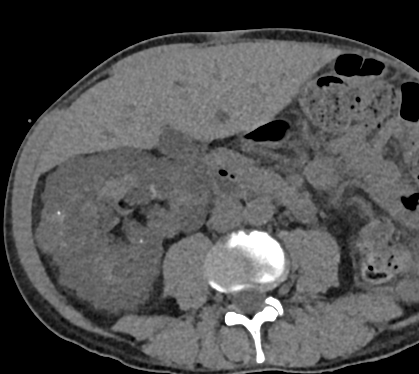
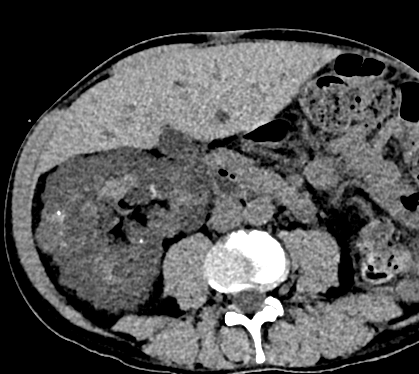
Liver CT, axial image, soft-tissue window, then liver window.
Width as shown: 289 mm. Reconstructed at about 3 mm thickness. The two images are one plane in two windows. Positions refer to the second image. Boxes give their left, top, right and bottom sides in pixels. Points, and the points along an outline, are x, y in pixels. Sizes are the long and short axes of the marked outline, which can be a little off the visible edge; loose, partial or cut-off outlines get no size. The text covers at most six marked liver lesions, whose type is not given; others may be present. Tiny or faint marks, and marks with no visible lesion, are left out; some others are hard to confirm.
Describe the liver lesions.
A hypoattenuating lesion is seen in the left liver lobe; it measures about 10 x 9 mm on this slice.
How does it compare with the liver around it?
It measures about 15 HU against about 55 HU in the liver around it.
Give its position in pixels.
Its outline runs through (218, 110) (222, 110) (228, 114) (228, 119) (225, 122) (219, 122) (216, 119) (215, 115).